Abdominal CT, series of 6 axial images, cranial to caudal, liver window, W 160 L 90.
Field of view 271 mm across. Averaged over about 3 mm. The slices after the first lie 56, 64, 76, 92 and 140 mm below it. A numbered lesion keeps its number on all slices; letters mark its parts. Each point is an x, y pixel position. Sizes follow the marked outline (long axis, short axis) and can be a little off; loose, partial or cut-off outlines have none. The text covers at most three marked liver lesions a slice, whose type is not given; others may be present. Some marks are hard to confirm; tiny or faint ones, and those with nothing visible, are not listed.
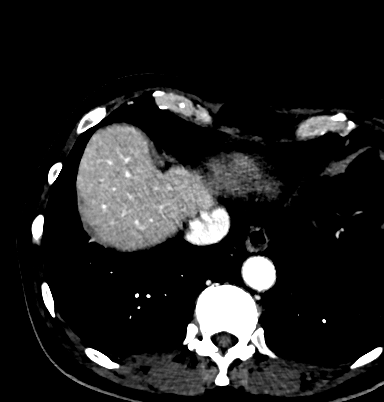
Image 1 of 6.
No marked lesion here. Liver attenuation is about 110 HU.
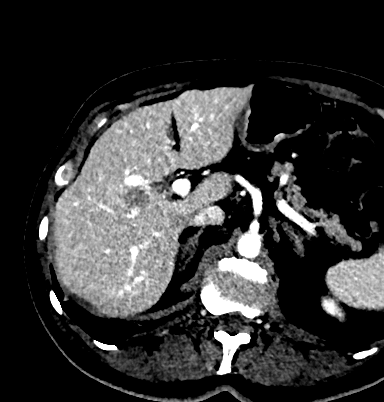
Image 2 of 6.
(1) Hypoattenuating lesion in the right liver lobe, about 18 x 15 mm. It measures about 85 HU against about 115 HU in the liver around it.
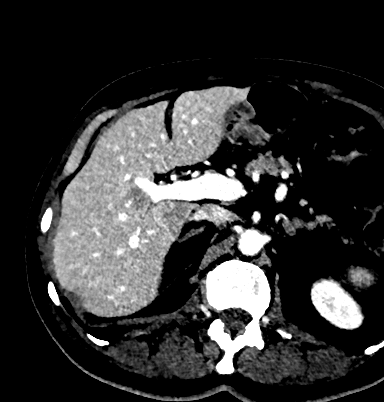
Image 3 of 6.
Two marked liver lesions are seen on this slice. (2) Rounded hypoattenuating lesion, 19 x 17 mm, in the liver, at (175, 214). (1) Hypoattenuating focal lesion, 16 x 14 mm, in the right hepatic lobe, at (139, 199). Lesion 2 is hypoattenuating to the liver parenchyma by about 20 HU (95 versus 115 HU).
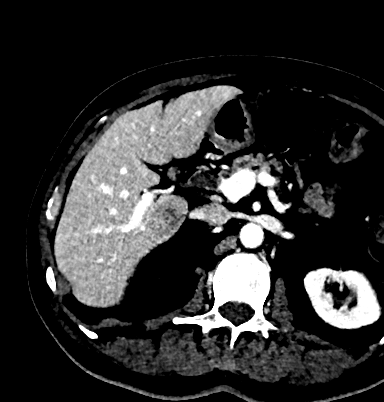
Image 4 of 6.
(2) A hypoattenuating lesion is seen mainly in the right lobe; it measures about 26 x 21 mm on this slice. It measures about 90 HU against about 120 HU in the liver around it. It is heterogeneous, ranging from about 55 to 115 HU.
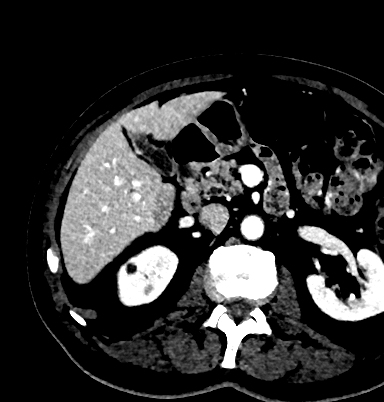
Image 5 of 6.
(2) Hypoattenuating focal lesion in the right hepatic lobe. It is larger on the slices above. It measures about 95 HU against about 120 HU in the liver around it. Location on the image: (160, 216).
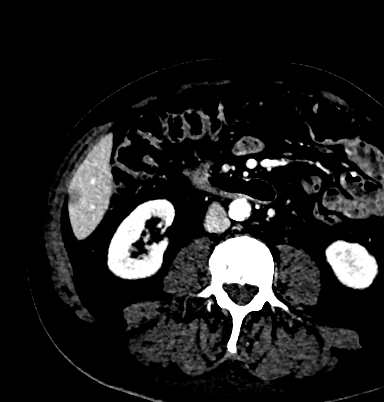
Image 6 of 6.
(3) Hypoattenuating lesion in the right lobe, about 9 mm. Location on the image: (74, 196).
Summary: These slices show three marked liver lesions in the right lobe.